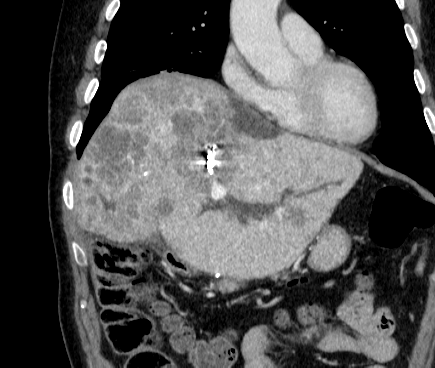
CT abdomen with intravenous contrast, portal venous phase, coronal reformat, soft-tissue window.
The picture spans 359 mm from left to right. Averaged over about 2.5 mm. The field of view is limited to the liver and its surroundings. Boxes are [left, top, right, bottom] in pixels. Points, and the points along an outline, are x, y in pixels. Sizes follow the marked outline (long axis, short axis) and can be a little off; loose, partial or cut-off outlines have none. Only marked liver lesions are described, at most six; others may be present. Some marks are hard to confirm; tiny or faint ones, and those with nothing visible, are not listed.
There are six marked areas on this plane; they are parts of three liver lesions. (1a) Large lobulated hypoattenuating part, in the liver, at (214, 129). (1b) Large hypoattenuating part, in the right liver lobe, subcapsular, at (117, 148). (1c) Hypoattenuating part in the right lobe, at (120, 219). (2) Rounded poorly enhancing, hypoattenuating focal lesion, 16 by 15 mm, in the liver, outline 162,198 166,198 170,200 172,203 172,210 168,215 164,216 157,214 155,210 155,206 158,200. (3) Hypoattenuating lesion, 16 by 13 mm, in the left liver lobe, outline 292,207 293,209 300,209 303,211 303,222 301,225 294,225 290,218 288,217 290,215 289,211. (1d) Hypoattenuating, poorly enhancing part in the right lobe, at (93, 201). Part 1a's attenuation is about 80 HU; the adjacent liver is about 110 HU. It is heterogeneous, ranging from about 25 to 125 HU. It could be a cluster of lesions or two adjacent lesions that have merged. It contains markedly hyperattenuating material (over 500 HU) at (210, 152).